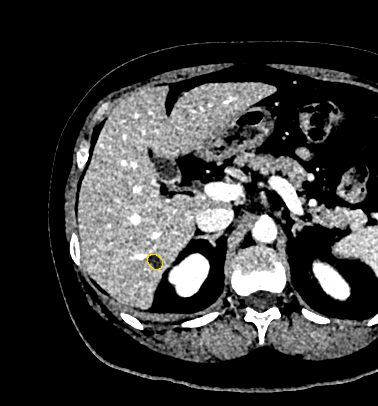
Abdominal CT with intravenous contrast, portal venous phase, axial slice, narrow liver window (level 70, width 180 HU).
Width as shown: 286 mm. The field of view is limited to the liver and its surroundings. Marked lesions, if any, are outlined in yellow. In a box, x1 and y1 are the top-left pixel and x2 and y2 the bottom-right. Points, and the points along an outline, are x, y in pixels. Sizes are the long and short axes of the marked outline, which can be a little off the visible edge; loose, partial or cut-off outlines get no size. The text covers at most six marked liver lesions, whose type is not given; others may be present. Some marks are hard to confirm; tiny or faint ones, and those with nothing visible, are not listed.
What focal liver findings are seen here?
A hypoattenuating lesion is seen in the right liver lobe, toward the back; it measures about 12 x 9 mm on this slice.
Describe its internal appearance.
Its attenuation is about 15 HU; the adjacent liver is about 100 HU. Its margin is well defined.